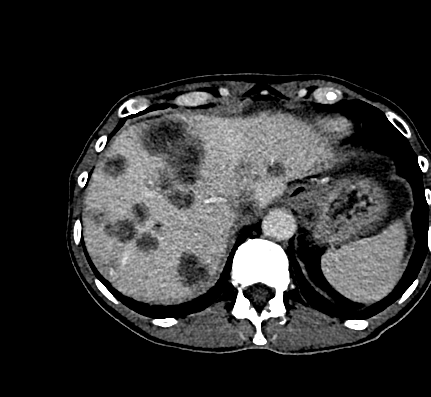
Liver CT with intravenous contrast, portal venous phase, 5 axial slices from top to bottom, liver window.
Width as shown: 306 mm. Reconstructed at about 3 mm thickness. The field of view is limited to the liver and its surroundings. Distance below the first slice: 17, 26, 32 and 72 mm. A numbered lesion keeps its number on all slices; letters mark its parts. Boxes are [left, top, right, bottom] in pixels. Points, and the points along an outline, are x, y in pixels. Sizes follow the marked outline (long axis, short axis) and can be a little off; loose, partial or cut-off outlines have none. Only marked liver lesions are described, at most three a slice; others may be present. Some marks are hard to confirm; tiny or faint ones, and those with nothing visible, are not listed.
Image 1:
This slice shows eight marked areas, which belong to seven liver lesions. (1) 68 x 36 mm hypoattenuating, poorly enhancing mass in the liver, within [139, 116, 204, 208]. (2a) Poorly enhancing, hypoattenuating part in the right liver lobe, at (126, 230). This slice passes near its upper end. (3) 28 x 24 mm rounded poorly enhancing, hypoattenuating lesion mainly in the right lobe, within [177, 252, 212, 286]. Lesion 1 is hypoattenuating to the liver parenchyma by about 50 HU (45 versus 95 HU).
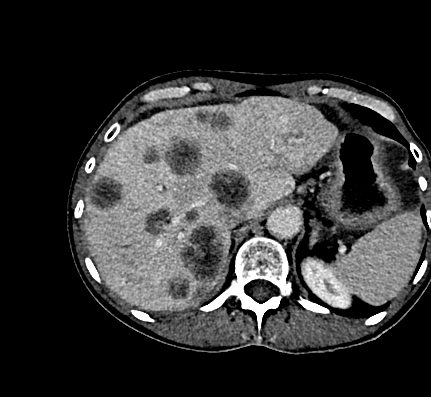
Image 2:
There are eight marked areas on this slice; they are parts of six liver lesions. (3) Lobulated hypoattenuating lesion, 58 x 33 mm overall, mostly in the right hepatic lobe, within [169, 225, 225, 298]. (4) 31 x 26 mm round hypoattenuating, poorly enhancing mass in the liver, within [209, 171, 249, 209]. (1a) Lobulated poorly enhancing, hypoattenuating part in the liver, at (183, 156). Lesion 3 measures about 45 HU against about 90 HU in the liver around it. It is partially enhancing, ranging from about 25 to 80 HU.
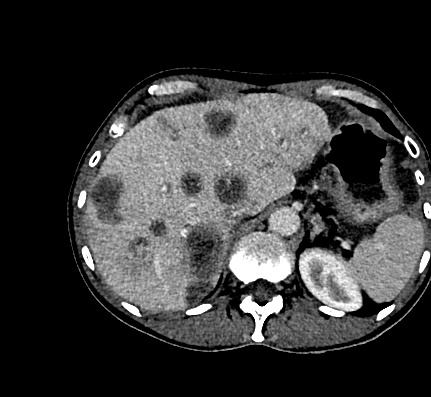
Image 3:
This slice shows at least seven marked areas, which belong to at least five liver lesions. (3a) Hypoattenuating, poorly enhancing part, 56 x 30 mm, in the liver, within [182, 225, 224, 302]. (2a) Poorly enhancing, hypoattenuating part in the right lobe, at (105, 195). This slice passes near its upper end. (4) 26 x 23 mm rounded poorly enhancing, hypoattenuating lesion in the liver, within [213, 174, 246, 204]. Part 3a is hypoattenuating to the liver parenchyma by about 40 HU (50 versus 90 HU).
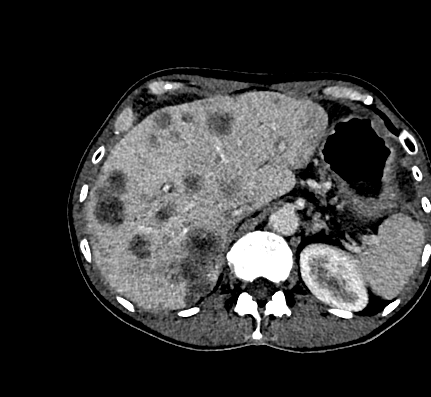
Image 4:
This slice shows ten marked areas, which belong to five liver lesions. (3a) 52 x 33 mm hypoattenuating, poorly enhancing part mainly in the right lobe, within [165, 228, 222, 300]. (2a) Ovoid poorly enhancing, hypoattenuating part, 40 x 24 mm, in the right liver lobe, within [93, 171, 125, 226]. (5) Round hypoattenuating, poorly enhancing focal lesion, 20 x 17 mm, in the liver, within [205, 112, 233, 135]. Part 3a measures about 50 HU against about 90 HU in the liver around it.
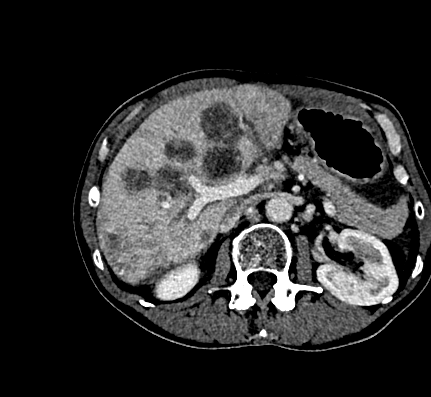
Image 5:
At least three marked liver lesions are seen on this slice. (2) Poorly enhancing, hypoattenuating lesion in the liver, 95 x 51 mm overall, within [122, 102, 244, 197]. (6) Round hypoattenuating lesion, 11 x 10 mm, in the right liver lobe, within [105, 234, 118, 248]. (7) Hypoattenuating lesion, 8 mm, in the liver, within [202, 232, 211, 241]. Lesion 2 measures about 45 HU against about 95 HU in the liver around it. It could be a cluster of lesions or two adjacent lesions that have merged.
Impression: These slices show 11 marked liver lesions in both lobes. The largest spans 117 mm transverse, 111 mm anteroposterior and 120 mm craniocaudal, volume about 160 mL.